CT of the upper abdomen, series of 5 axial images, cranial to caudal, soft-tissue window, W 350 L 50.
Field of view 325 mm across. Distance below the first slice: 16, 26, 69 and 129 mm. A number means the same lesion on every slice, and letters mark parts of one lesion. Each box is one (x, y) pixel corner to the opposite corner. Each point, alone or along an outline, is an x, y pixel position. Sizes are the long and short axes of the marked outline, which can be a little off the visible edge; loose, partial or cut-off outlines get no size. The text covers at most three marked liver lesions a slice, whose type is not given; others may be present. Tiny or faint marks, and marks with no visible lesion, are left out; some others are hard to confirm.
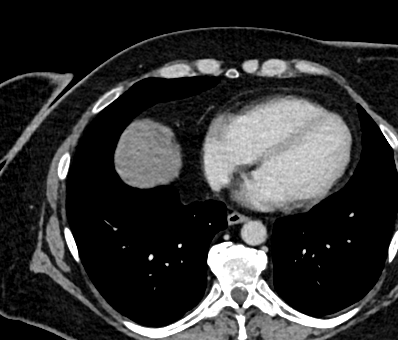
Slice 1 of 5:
(1) A hypoattenuating focal lesion is seen in the liver. This slice passes near its upper end. Its attenuation is about 35 HU; the adjacent liver is about 55 HU. Position: (160, 135).
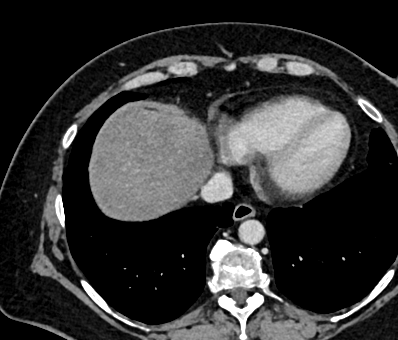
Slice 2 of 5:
(1) Hypoattenuating lesion in the liver. It measures about 50 HU against about 70 HU in the liver around it. It lies at (166, 131).
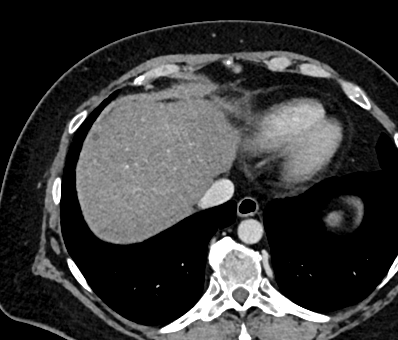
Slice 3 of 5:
(2) A hypoattenuating lesion is seen in the right liver lobe; it measures about 7 mm on this slice. It is too small to characterize. Its bounding box is (92, 133) to (98, 140).
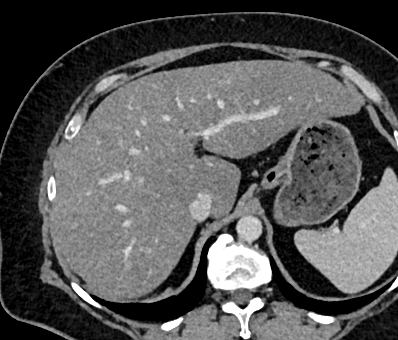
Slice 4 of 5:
No marked lesion here. Liver attenuation is about 60 HU.
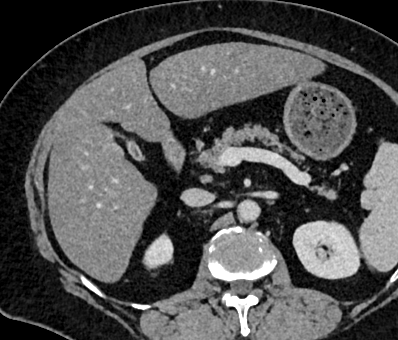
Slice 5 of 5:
No focal liver lesion is marked on this slice. Liver attenuation is about 60 HU.
Impression: The scan holds two marked liver lesions.